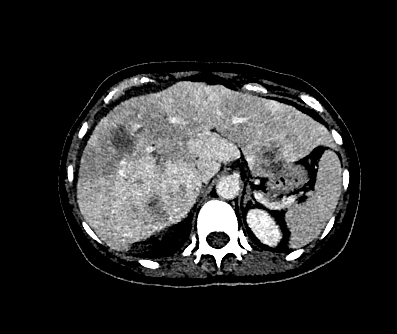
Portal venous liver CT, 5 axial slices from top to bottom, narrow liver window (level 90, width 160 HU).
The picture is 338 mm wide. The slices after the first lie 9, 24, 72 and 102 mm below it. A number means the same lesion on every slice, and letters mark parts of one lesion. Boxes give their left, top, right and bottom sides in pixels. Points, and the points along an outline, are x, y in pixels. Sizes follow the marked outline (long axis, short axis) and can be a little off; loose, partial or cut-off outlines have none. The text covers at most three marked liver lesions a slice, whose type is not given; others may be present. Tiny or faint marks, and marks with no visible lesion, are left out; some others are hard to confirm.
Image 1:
At least three marked liver lesions are seen on this slice. (1) 2.8 x 2.5 cm hypoattenuating lesion in the liver, within left=255, top=141, right=285, bottom=173. (2) 2.4 x 1.9 cm hypoattenuating, poorly enhancing lesion in the right hepatic lobe, within left=110, top=126, right=133, bottom=153. (3) Hypoattenuating lesion in the right hepatic lobe, toward the back, at (154, 205). This slice passes near its lower end. Lesion 1 is hypoattenuating to the liver parenchyma by about 30 HU (75 versus 105 HU).
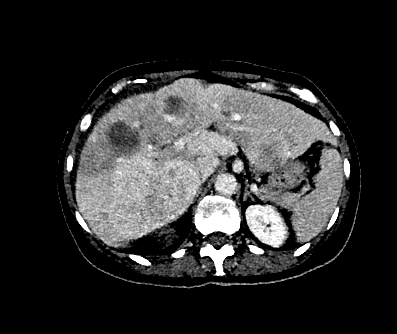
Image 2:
At least four marked liver lesions are seen on this slice. (2) Round hypoattenuating, poorly enhancing lesion, 3.2 x 3.0 cm, in the right lobe, within left=106, top=122, right=140, bottom=156. (1) Slightly hypoattenuating lesion in the liver, at (269, 158). (4) Round hypoattenuating lesion, 1.9 x 1.7 cm, in the liver, within left=165, top=96, right=184, bottom=114. Lesion 2 is hypoattenuating to the liver parenchyma by about 45 HU (55 versus 100 HU).
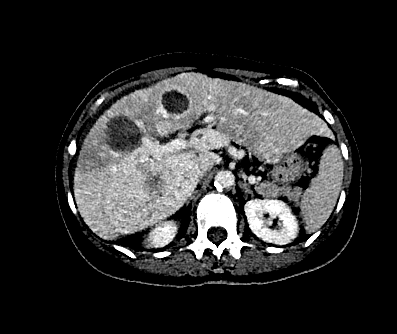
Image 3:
This slice shows three marked liver lesions. (2) Round poorly enhancing, hypoattenuating lesion, 3.4 x 3.1 cm, in the right hepatic lobe, within left=105, top=116, right=141, bottom=152. (4) Hypoattenuating lesion, 2.4 x 1.9 cm, in the liver, within left=163, top=91, right=188, bottom=113. (5) Round hypoattenuating lesion, 1.7 x 1.5 cm, in the right liver lobe, within left=146, top=173, right=162, bottom=191. Lesion 2 is hypoattenuating to the liver parenchyma by about 60 HU (45 versus 105 HU). Its margin is well defined.
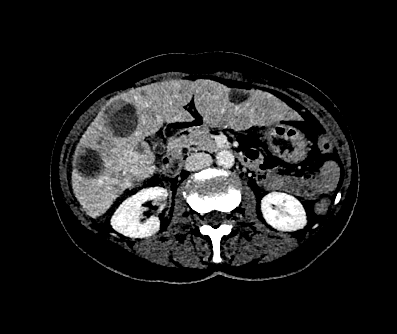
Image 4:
This slice shows four marked areas, which belong to three liver lesions. (6a) 3.3 x 3.0 cm round poorly enhancing, hypoattenuating part in the right liver lobe, toward the front, within left=103, top=100, right=138, bottom=137. (7) Rounded poorly enhancing, hypoattenuating focal lesion, 2.7 x 2.4 cm, in the right hepatic lobe, within left=75, top=148, right=104, bottom=177. (8) Ovoid hypoattenuating lesion, 1.8 x 1.3 cm, in the left liver lobe, subcapsular, within left=229, top=89, right=248, bottom=104. Part 6a measures about 45 HU against about 100 HU in the liver around it.
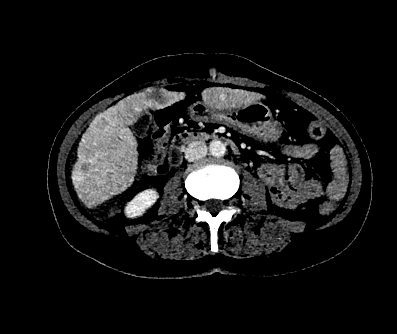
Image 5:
(9) Ovoid hypoattenuating lesion in the liver, about 1.4 x 1.0 cm. It measures about 60 HU against about 100 HU in the liver around it. It lies within left=149, top=91, right=164, bottom=103.
Conclusion: The scan holds more than 15 marked liver lesions in both lobes. The largest by volume has a longest axial diameter of 34 mm over all slices, spans 45 mm from top to bottom and holds about 26 mL.